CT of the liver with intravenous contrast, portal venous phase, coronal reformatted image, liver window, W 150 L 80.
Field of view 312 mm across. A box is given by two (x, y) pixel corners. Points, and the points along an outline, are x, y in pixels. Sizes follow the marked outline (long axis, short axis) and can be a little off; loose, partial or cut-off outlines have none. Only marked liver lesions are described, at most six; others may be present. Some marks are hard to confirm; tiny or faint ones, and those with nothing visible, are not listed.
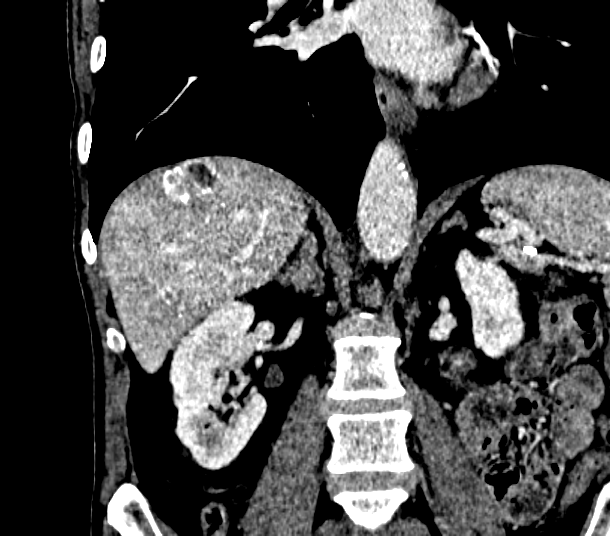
Heterogeneous lesion in the right lobe, abutting the liver capsule, about 26 by 22 mm. Its outline runs through (191, 162) (204, 164) (213, 176) (213, 183) (211, 187) (203, 191) (195, 199) (185, 204) (174, 204) (165, 193) (163, 174) (167, 168) (182, 166).